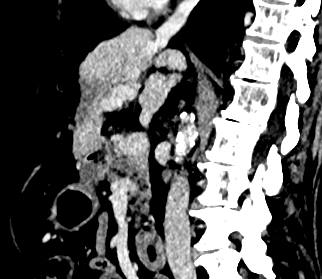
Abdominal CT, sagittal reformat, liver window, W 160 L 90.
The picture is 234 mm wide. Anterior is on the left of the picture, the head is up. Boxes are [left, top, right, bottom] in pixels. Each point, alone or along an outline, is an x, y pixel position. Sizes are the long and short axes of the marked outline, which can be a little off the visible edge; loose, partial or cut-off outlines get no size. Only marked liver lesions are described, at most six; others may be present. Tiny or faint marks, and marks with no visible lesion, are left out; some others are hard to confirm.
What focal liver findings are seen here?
A hypoattenuating lesion is seen in the left hepatic lobe.
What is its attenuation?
It measures about 85 HU against about 120 HU in the liver around it.
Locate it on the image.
Location on the image: (94, 91).